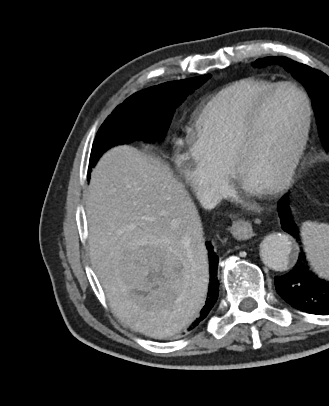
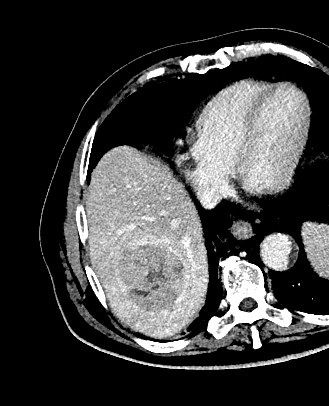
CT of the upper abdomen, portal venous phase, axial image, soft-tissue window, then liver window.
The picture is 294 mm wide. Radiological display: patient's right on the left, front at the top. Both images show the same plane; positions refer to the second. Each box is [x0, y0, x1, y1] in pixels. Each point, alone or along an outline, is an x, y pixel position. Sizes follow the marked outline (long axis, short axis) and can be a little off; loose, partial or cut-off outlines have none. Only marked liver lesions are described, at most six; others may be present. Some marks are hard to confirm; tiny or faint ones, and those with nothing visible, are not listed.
Description: Round slightly hypoattenuating mass in the right lobe, about 66 by 57 mm. Its attenuation is about 80 HU; the adjacent liver is about 95 HU. Location on the image: [120, 239, 185, 310].
Summary: Round slightly hypoattenuating mass in the right lobe, 6.6 cm on this slice.